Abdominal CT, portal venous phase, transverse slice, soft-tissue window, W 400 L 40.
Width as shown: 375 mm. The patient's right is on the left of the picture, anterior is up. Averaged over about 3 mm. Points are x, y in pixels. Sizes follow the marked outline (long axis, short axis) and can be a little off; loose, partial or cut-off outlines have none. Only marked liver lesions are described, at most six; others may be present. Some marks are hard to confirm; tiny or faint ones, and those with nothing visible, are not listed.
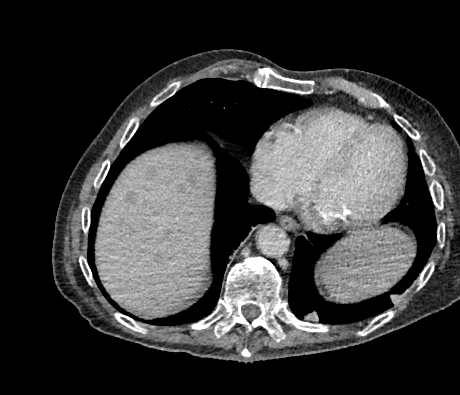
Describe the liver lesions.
This slice shows four marked areas, which belong to three liver lesions. (1) Hypoattenuating lesion, 10 by 10 mm, in the right liver lobe, at (131, 197). (2a) Hypoattenuating part in the liver, at (193, 178). (3) Hypoattenuating lesion, 9 mm, in the right lobe, at (151, 171). (2b) Hypoattenuating part, in the liver, at (181, 187).
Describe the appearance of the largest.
Lesion 1's attenuation is about 70 HU; the adjacent liver is about 105 HU.